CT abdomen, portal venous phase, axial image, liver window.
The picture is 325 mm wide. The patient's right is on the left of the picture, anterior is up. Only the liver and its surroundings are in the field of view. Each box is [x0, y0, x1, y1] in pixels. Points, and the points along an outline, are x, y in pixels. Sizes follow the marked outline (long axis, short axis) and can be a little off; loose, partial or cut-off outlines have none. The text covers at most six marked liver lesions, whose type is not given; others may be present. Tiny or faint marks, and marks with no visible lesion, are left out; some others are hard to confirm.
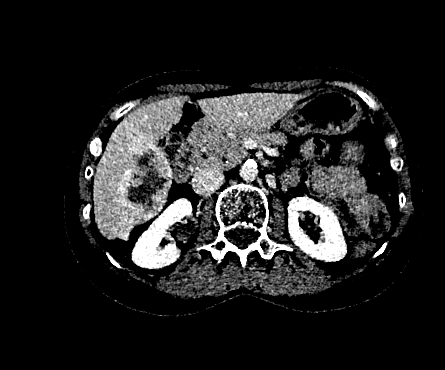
An oval hypoattenuating mass lesion is seen in the right lobe; it measures about 46 x 33 mm on this slice. It measures about 80 HU against about 120 HU in the liver around it. It is partially enhancing, ranging from about 30 to 135 HU. Its bounding box is [121, 153, 171, 213].